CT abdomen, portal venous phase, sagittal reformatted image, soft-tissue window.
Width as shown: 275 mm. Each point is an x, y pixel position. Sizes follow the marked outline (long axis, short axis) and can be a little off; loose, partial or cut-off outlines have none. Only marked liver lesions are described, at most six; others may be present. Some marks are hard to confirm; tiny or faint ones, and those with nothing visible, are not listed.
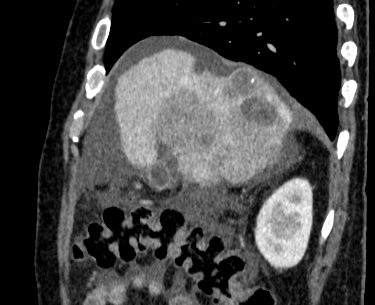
At least two marked liver lesions are seen on this plane. (1) 50 x 46 mm round hypoattenuating lesion in the right liver lobe, at (186, 122). (2) Hypoattenuating mass, in the right liver lobe, at (257, 111). Lesion 1 is hypoattenuating to the liver parenchyma by about 30 HU (85 versus 115 HU).